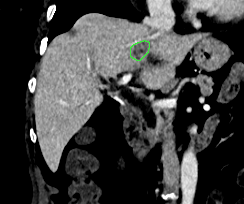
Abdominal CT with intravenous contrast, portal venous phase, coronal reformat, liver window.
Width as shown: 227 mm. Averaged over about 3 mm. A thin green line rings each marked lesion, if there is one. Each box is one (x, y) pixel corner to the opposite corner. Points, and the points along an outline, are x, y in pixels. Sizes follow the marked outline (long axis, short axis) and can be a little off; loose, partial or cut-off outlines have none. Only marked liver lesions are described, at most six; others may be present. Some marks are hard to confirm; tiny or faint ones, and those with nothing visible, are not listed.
There is a hypoattenuating lesion in the liver, measuring about 20 x 13 mm. It is hypoattenuating to the liver parenchyma by about 35 HU (90 versus 125 HU).